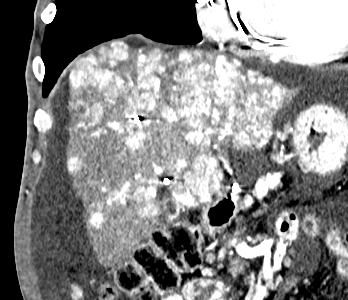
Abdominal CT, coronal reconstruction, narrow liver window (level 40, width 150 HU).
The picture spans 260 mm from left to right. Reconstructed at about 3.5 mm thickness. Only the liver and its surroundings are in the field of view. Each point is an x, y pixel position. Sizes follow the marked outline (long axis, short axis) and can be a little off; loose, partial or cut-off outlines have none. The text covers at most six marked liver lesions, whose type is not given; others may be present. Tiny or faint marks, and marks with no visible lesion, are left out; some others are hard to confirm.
This plane shows four marked areas, which belong to three liver lesions. (1a) Large lobulated hyperattenuating part in the liver, at (206, 113). (1b) Hyperattenuating part, in the liver, at (145, 176). (2) Round hyperattenuating focal lesion, 12 by 10 mm, in the right liver lobe, at (74, 163). (3) Hyperattenuating lesion, 10 by 8 mm, in the right hepatic lobe, at (97, 219). Part 1a is hyperattenuating to the liver parenchyma by about 50 HU (80 versus 30 HU). Its attenuation is heterogeneous. It could be a cluster of lesions or two adjacent lesions that have merged. It contains markedly hyperattenuating material (over 1000 HU).